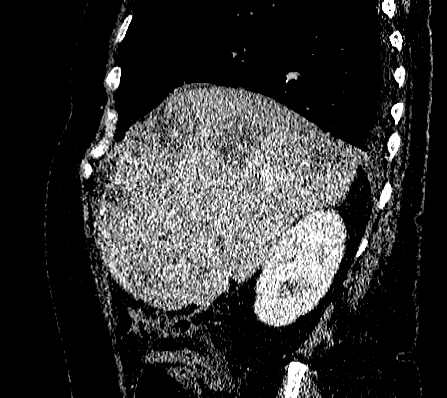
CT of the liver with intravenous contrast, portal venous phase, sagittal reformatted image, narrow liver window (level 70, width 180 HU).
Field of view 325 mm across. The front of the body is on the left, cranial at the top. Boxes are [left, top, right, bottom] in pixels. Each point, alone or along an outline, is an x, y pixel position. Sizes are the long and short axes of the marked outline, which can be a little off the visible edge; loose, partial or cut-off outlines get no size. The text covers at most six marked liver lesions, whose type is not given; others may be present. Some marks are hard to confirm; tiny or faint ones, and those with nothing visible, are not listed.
There are six marked areas on this plane; they are parts of five liver lesions. (1) Hypoattenuating lesion in the liver, subcapsular, at (170, 127). (2) Hypoattenuating mass, 41 by 34 mm, mostly in the right hepatic lobe, within [211, 111, 259, 166]. (3) Hypoattenuating mass lesion, in the right hepatic lobe, posteriorly, subcapsular, at (316, 148). (4) Poorly enhancing, hypoattenuating focal lesion, in the liver, at (123, 201). Only its margin lies in this plane. (5a) Hypoattenuating part in the right liver lobe, at (199, 269). (5b) Hypoattenuating part, in the liver, at (175, 259). Lesion 1 measures about 60 HU against about 85 HU in the liver around it.